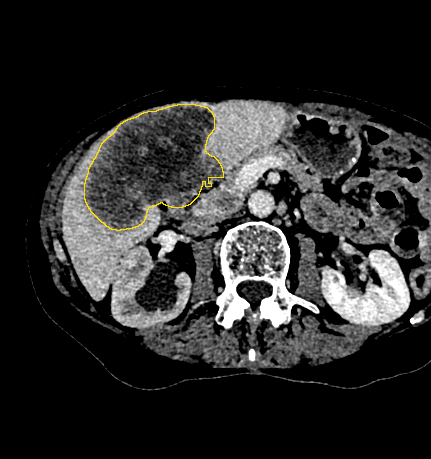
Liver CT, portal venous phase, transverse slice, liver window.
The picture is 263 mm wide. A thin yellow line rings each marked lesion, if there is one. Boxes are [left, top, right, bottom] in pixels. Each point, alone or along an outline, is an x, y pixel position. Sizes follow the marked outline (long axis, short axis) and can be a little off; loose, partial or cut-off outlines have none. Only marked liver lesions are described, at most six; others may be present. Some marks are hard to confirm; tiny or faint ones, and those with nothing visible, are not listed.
- Findings: This slice shows a hypoattenuating, poorly enhancing mass lesion mostly in the right hepatic lobe, about 9.5 x 6.4 cm.
- Appearance: It measures about 40 HU against about 100 HU in the liver around it.
- Impression: Hypoattenuating, poorly enhancing mass lesion mostly in the right hepatic lobe, 9.5 cm on this slice.